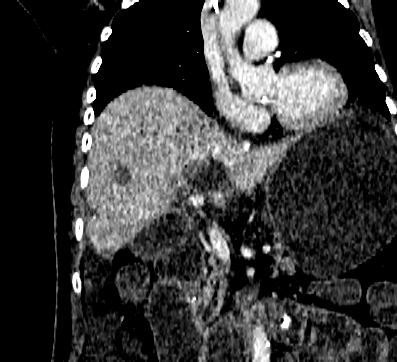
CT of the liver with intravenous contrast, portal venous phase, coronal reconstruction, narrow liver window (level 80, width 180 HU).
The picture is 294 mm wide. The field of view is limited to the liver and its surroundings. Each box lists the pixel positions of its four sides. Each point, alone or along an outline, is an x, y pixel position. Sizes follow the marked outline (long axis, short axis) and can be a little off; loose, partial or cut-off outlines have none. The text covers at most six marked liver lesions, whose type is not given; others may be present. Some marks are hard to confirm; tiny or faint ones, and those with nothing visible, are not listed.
This plane shows three marked liver lesions. (1) 33 by 26 mm hypoattenuating lesion in the liver, within left=183, top=157, right=227, bottom=191. (2) Hypoattenuating, poorly enhancing lesion, in the right liver lobe, at (118, 172). (3) Hypoattenuating focal lesion, 8 by 6 mm, in the right hepatic lobe, within left=87, top=208, right=97, bottom=218. At this size, lesion 3 is too small to characterize. Lesion 1's attenuation is about 25 HU; the adjacent liver is about 95 HU. It is partially enhancing, ranging from about 0 to 70 HU. It is well defined.